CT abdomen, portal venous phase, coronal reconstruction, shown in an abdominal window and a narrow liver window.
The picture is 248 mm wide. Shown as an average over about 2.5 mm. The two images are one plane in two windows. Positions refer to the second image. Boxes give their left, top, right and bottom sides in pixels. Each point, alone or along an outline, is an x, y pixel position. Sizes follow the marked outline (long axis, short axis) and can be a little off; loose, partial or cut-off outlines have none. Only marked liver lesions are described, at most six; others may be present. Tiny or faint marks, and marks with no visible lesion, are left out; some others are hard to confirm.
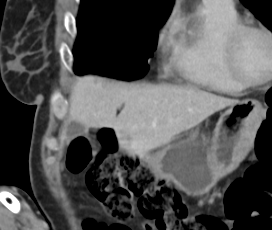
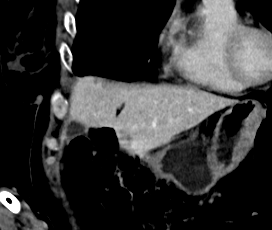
This plane shows a hypoattenuating lesion in the liver, about 7 by 4 mm. It is too small to characterize. Its bounding box is left=124, top=136, right=131, bottom=140.